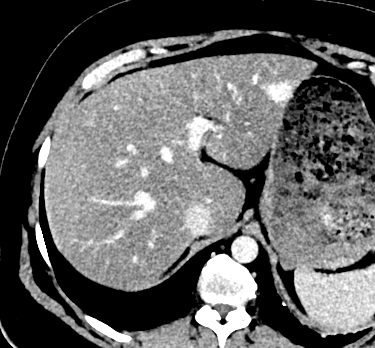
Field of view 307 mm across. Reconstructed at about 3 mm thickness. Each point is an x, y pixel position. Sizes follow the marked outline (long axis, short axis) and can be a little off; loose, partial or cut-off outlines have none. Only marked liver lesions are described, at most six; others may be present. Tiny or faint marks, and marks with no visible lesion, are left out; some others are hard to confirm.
CT of the upper abdomen, axial slice, narrow liver window (level 40, width 180 HU).
- Findings: There is an oval hyperattenuating focal lesion in the left liver lobe, measuring about 2.2 x 1.5 cm.
- Appearance: It measures about 130 HU against about 55 HU in the liver around it.
- Impression: Oval hyperattenuating focal lesion in the left liver lobe, up to 2.2 cm here.